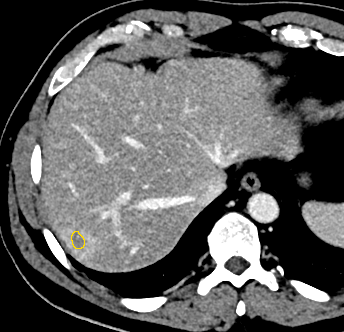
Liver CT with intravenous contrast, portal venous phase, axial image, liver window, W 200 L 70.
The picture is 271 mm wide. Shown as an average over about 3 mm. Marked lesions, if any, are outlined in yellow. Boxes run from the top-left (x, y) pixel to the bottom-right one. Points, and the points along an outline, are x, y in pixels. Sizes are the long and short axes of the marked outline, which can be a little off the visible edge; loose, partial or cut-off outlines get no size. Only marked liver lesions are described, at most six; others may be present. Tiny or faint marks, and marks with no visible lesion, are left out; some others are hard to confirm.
Findings: Ovoid hypoattenuating lesion in the right hepatic lobe, posteriorly, about 1.3 x 0.9 cm. It measures about 75 HU against about 100 HU in the liver around it.
IMPRESSION: Ovoid hypoattenuating lesion in the right hepatic lobe, up to 1.3 cm here.